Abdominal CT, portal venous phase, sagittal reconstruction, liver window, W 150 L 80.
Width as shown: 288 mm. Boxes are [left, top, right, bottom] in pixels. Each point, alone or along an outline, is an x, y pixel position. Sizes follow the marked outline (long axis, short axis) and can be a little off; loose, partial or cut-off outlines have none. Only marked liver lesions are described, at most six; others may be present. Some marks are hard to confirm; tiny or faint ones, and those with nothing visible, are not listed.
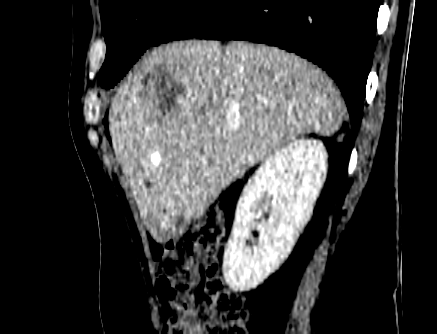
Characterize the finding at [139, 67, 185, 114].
Hypoattenuating lesion mainly in the right lobe, about 32 by 31 mm. Its attenuation is about 65 HU; the adjacent liver is about 95 HU.
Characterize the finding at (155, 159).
Markedly hyperattenuating lesion in the right liver lobe. This plane passes near its edge. It contains markedly hyperattenuating material (over 300 HU) at (155, 158).
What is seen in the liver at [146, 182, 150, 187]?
Hypoattenuating lesion in the right hepatic lobe, about 4 mm. At this size it is too small to characterize.